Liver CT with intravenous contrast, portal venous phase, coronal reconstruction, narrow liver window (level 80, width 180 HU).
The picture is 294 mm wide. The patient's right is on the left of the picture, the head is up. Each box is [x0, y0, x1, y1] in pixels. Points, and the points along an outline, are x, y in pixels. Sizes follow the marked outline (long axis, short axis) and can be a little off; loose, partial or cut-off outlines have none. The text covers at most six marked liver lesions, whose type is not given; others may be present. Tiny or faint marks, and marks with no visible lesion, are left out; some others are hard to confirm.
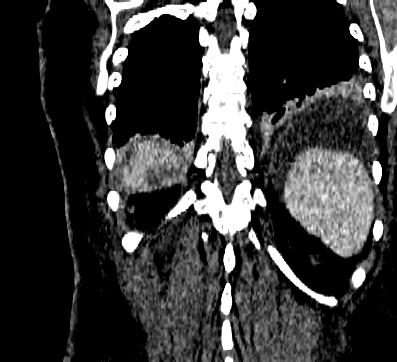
On this image: Poorly enhancing, hypoattenuating lesion in the right hepatic lobe. It measures about 45 HU against about 95 HU in the liver around it. Location on the image: (156, 177).
Conclusion: Poorly enhancing, hypoattenuating lesion in the right hepatic lobe.